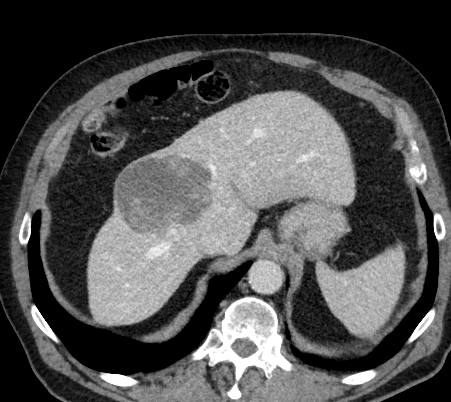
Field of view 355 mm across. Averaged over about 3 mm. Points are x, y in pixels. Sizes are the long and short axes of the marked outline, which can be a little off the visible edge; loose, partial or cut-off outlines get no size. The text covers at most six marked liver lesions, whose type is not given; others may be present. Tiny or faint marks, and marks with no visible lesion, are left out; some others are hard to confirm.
CT of the upper abdomen with intravenous contrast, portal venous phase, axial image, abdominal window (level 50, width 400 HU).
There is an ovoid hypoattenuating mass in the liver, subcapsular, measuring about 79 x 60 mm. It measures about 45 HU against about 130 HU in the liver around it. It is partially enhancing, ranging from about 20 to 85 HU. Its margin is well defined.